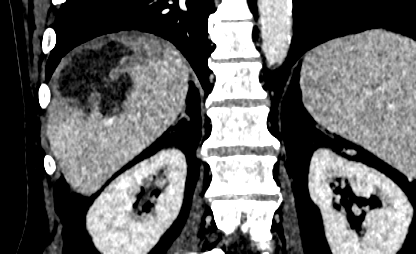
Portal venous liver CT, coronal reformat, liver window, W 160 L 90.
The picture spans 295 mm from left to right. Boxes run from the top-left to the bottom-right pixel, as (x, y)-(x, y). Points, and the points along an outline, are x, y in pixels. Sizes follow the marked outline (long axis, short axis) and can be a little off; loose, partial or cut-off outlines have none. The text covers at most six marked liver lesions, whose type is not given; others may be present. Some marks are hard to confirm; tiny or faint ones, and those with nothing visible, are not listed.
On this image: Hypoattenuating lesion in the right liver lobe, subcapsular, about 69 x 54 mm. It is hypoattenuating to the liver parenchyma by about 75 HU (30 versus 105 HU). It is partially enhancing, ranging from about 10 to 75 HU. Its outline runs through (105, 37) (129, 39) (133, 44) (143, 48) (147, 54) (147, 57) (127, 69) (132, 80) (132, 88) (124, 103) (124, 109) (113, 116) (104, 116) (98, 110) (83, 113) (78, 109) (72, 108) (59, 94) (56, 84) (57, 73) (72, 52) (76, 49) (86, 47) (97, 39).
IMPRESSION: Hypoattenuating lesion in the right liver lobe, up to 6.9 cm here.